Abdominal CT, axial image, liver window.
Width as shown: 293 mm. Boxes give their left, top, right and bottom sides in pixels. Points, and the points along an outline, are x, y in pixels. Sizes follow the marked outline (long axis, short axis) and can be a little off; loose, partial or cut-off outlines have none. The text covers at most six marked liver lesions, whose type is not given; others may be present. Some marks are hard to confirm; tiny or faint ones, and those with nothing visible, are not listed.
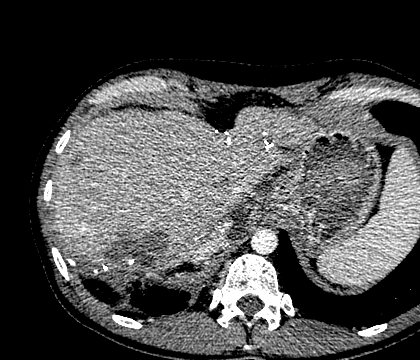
This slice shows at least two marked liver lesions. (1) 4.7 x 2.5 cm hypoattenuating mass in the right lobe, posteriorly, within left=105, top=231, right=168, bottom=268. (2) Hypoattenuating lesion, in the right lobe, at (75, 161). This slice passes near its upper end. Lesion 1 measures about 45 HU against about 85 HU in the liver around it.